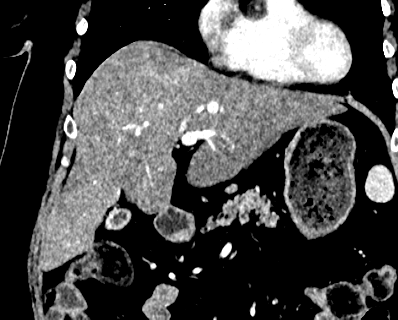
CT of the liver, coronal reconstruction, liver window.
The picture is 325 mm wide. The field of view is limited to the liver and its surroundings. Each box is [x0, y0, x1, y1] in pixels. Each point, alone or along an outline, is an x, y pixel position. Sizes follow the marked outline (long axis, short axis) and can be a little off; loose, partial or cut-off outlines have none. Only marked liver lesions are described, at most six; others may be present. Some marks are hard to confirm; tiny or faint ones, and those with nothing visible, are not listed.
On this image: Hypoattenuating focal lesion in the liver. Its attenuation is about 50 HU; the adjacent liver is about 75 HU. Location on the image: (161, 57).
Conclusion: Hypoattenuating focal lesion in the liver on this plane.